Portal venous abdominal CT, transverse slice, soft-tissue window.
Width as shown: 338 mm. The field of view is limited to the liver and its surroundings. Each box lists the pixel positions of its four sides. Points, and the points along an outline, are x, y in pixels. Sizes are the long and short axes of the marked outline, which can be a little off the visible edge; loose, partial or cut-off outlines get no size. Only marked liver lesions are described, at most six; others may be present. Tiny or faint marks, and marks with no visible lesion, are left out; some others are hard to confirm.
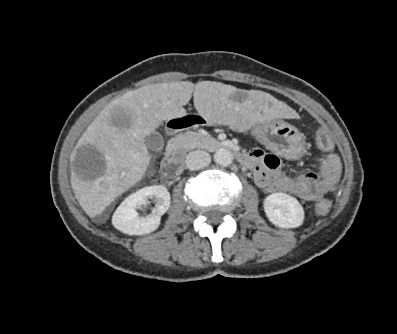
On this image: Three marked liver lesions are seen on this slice. (1) 33 by 29 mm round hypoattenuating mass lesion in the right liver lobe, outline (84, 144) (93, 145) (103, 154) (105, 159) (106, 163) (105, 173) (93, 180) (84, 180) (80, 178) (74, 172) (72, 167) (72, 160) (77, 148). (2) 24 by 22 mm hypoattenuating, poorly enhancing lesion in the right liver lobe, toward the front, outline (115, 105) (123, 106) (129, 109) (133, 114) (134, 117) (133, 123) (126, 130) (120, 131) (109, 124) (108, 121) (109, 112) (111, 108). (3) 15 by 11 mm oval poorly enhancing, hypoattenuating lesion in the left lobe, subcapsular, outline (237, 90) (242, 90) (247, 94) (246, 98) (240, 102) (234, 101) (230, 98) (231, 94). Lesion 1 is hypoattenuating to the liver parenchyma by about 70 HU (30 versus 100 HU). It is well circumscribed.
IMPRESSION: Three liver lesions in both lobes, the largest 3.3 cm on this slice. All are hypoattenuating to the liver.